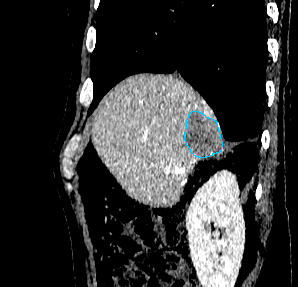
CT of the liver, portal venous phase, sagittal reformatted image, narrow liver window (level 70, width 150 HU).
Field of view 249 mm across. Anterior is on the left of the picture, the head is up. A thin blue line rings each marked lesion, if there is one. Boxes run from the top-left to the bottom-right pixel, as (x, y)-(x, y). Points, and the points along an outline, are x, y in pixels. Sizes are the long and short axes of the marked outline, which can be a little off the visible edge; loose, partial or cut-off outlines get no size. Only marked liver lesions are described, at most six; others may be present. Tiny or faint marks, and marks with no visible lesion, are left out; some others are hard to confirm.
A hypoattenuating mass is seen in the right hepatic lobe, posteriorly; it measures about 40 x 30 mm on this plane. It measures about 65 HU against about 95 HU in the liver around it.